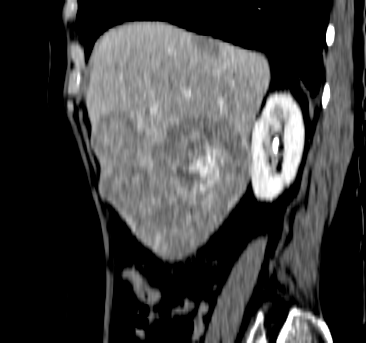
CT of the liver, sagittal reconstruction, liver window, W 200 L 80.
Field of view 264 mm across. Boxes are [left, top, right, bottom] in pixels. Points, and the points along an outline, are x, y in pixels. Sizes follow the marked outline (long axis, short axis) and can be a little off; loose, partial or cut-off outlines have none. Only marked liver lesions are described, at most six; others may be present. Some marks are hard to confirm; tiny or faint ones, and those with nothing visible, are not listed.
Two marked liver lesions are seen on this plane. (1) Large hypoattenuating lesion in the liver, subcapsular, at (201, 165). (2) Hypoattenuating lesion in the liver, abutting the liver capsule, at (210, 50). Only its margin lies in this plane. Lesion 1 is hypoattenuating to the liver parenchyma by about 20 HU (80 versus 100 HU). Its attenuation is heterogeneous, from about 65 to 115 HU. Its outline is notched, as when neighboring lesions touch.